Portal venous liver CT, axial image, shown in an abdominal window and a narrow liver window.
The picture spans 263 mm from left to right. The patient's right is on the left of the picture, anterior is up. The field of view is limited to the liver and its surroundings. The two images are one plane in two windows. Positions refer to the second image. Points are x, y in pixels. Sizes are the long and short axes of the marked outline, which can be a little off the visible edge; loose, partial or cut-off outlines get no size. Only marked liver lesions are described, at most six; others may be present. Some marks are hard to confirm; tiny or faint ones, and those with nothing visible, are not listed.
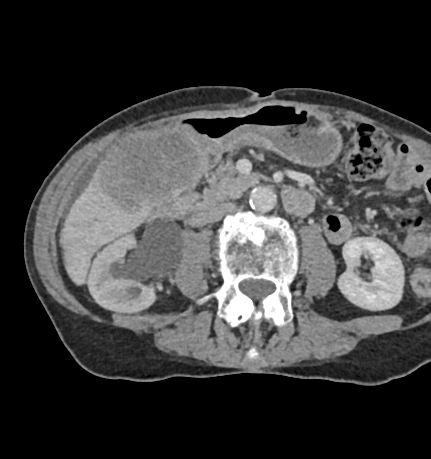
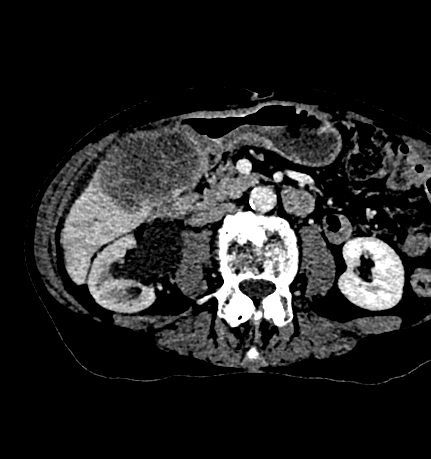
On this image: A hypoattenuating, poorly enhancing lesion is seen mostly in the right hepatic lobe; it measures about 66 by 42 mm on this slice. It is hypoattenuating to the liver parenchyma by about 40 HU (50 versus 90 HU).
Impression: Hypoattenuating, poorly enhancing lesion mostly in the right hepatic lobe, 6.6 cm on this slice.